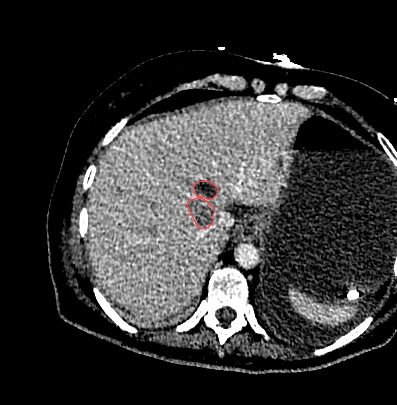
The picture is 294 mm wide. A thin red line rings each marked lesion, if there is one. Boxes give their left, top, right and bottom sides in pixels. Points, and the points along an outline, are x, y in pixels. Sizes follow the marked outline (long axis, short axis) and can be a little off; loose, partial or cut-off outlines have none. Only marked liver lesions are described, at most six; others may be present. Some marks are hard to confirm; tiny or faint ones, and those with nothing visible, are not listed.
Portal venous abdominal CT, axial slice, liver window, W 180 L 80.
Findings: One marked liver lesion appears as two separate parts on this slice. (1a) Hypoattenuating part, 23 x 16 mm, in the liver, at (202, 212). (1b) Ovoid hypoattenuating part, 17 x 12 mm, in the liver, at (205, 189). Part 1a measures about 65 HU against about 95 HU in the liver around it.